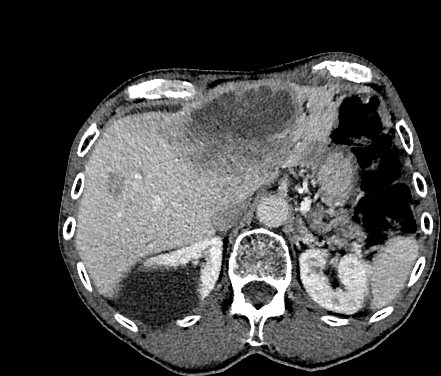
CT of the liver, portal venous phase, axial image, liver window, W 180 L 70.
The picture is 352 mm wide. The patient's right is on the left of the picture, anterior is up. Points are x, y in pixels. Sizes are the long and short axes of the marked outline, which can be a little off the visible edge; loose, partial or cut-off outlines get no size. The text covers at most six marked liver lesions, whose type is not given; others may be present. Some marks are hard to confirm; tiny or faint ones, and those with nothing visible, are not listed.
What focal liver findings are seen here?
Three marked liver lesions are seen on this slice. (1) Oval hypoattenuating, poorly enhancing mass, 97 x 67 mm, mainly in the left lobe, at (233, 132). (2) 22 x 19 mm rounded hypoattenuating lesion in the left lobe, at (315, 153). (3) Hypoattenuating lesion, 19 x 16 mm, in the right liver lobe, at (115, 184).
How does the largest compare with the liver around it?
Lesion 1 is hypoattenuating to the liver parenchyma by about 40 HU (45 versus 85 HU).